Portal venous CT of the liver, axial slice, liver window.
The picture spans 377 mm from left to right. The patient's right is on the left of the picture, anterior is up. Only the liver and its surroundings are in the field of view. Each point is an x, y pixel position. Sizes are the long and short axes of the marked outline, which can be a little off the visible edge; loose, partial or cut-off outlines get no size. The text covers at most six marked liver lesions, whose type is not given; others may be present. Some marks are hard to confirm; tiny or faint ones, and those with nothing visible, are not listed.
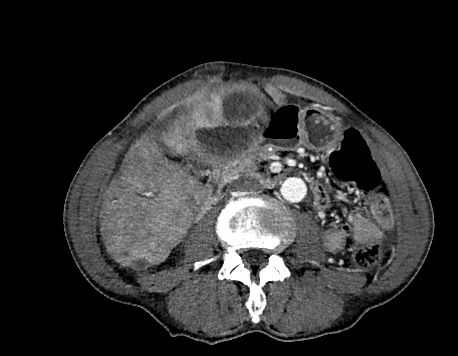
This slice shows two marked liver lesions. (1) Large poorly enhancing, hypoattenuating lesion mostly in the left hepatic lobe, at (239, 108). It is larger on the slices above. (2) Rounded hypoattenuating lesion, 1.2 x 1.0 cm, in the right hepatic lobe, at (140, 265). Lesion 1 measures about 35 HU against about 75 HU in the liver around it. It could be a cluster of lesions or two adjacent lesions that have merged.